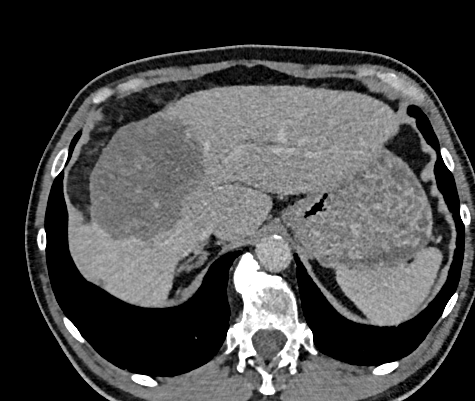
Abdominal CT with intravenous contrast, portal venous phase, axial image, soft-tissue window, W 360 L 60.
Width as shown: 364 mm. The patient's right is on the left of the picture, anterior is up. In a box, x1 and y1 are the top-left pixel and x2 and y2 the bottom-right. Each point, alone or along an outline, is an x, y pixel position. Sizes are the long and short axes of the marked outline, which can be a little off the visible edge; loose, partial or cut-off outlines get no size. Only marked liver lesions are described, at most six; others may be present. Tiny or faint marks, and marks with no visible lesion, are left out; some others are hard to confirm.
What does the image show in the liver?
This slice shows an ovoid poorly enhancing, hypoattenuating lesion mostly in the right hepatic lobe, subcapsular, about 10.4 x 7.5 cm.
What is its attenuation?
It is hypoattenuating to the liver parenchyma by about 50 HU (40 versus 90 HU).
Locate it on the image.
Its bounding box is x1=91 y1=117 x2=203 y2=240.